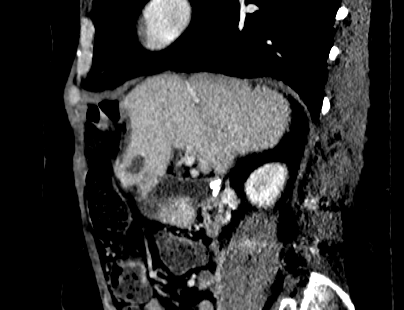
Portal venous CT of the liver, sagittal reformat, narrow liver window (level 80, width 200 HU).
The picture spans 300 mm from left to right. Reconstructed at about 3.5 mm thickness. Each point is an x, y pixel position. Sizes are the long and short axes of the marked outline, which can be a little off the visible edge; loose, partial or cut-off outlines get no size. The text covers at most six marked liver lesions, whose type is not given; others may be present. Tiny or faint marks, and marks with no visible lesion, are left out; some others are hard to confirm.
{"findings": "A hypoattenuating, poorly enhancing focal lesion is seen in the liver; it measures about 17 by 12 mm on this plane.", "appearance": "Its attenuation is about 45 HU; the adjacent liver is about 105 HU. It is well circumscribed.", "impression": "Hypoattenuating, poorly enhancing focal lesion, 1.7 cm, in the liver."}